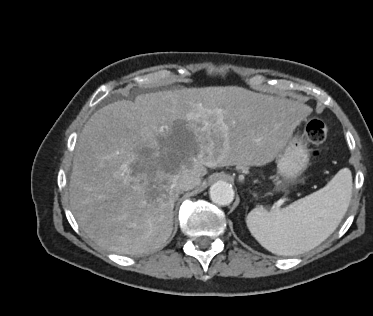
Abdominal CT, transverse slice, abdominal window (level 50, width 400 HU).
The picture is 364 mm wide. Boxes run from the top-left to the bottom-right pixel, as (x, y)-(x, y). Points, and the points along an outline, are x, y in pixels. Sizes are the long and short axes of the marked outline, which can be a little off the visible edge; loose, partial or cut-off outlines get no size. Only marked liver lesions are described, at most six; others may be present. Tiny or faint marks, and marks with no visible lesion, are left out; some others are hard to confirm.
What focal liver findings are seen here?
A large lobulated hypoattenuating mass lesion is seen in the liver.
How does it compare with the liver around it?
It is hypoattenuating to the liver parenchyma by about 35 HU (50 versus 85 HU). Its attenuation is heterogeneous, from about 25 to 90 HU. It could be a cluster of lesions or two adjacent lesions that have merged.
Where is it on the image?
It lies at (181, 142).